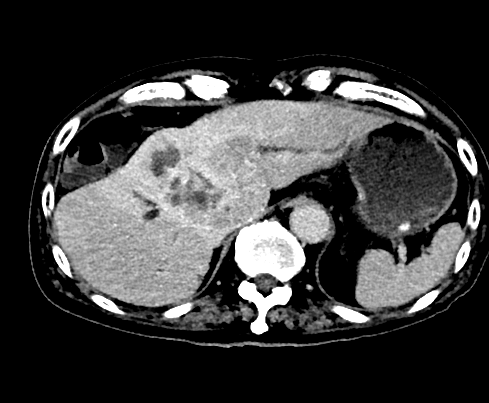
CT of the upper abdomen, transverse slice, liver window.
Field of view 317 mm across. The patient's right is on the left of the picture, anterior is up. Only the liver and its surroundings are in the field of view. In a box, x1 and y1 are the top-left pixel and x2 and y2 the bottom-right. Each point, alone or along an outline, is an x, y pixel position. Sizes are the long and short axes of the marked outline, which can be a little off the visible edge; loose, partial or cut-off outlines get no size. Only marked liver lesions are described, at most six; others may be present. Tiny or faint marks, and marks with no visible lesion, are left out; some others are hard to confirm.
This slice shows two marked areas that join into one lesion outside it. (1a) Large hypoattenuating part mostly in the right hepatic lobe, at (195, 192). (1b) 3.2 x 2.2 cm slightly hypoattenuating part in the liver, within x1=210 y1=138 x2=254 y2=179. Part 1a is hypoattenuating to the liver parenchyma by about 35 HU (75 versus 110 HU). It is heterogeneous, ranging from about 45 to 105 HU. It may consist of adjoining lesions.